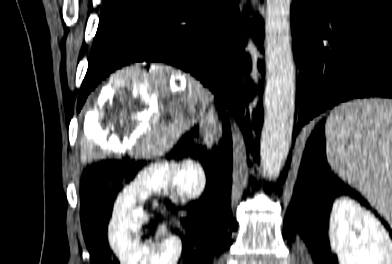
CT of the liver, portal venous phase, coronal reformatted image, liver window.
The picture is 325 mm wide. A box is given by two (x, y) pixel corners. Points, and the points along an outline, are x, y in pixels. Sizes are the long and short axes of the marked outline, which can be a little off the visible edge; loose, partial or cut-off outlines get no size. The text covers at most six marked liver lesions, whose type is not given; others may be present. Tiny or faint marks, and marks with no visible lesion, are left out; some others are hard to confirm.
- Findings: Large lobulated heterogeneous lesion in the right liver lobe.
- Appearance: Its outline is notched, as when neighboring lesions touch. A markedly hyperattenuating focus of over 300 HU lies within it at (91, 119).
- Position: (140, 97).
- Impression: Large lobulated heterogeneous lesion in the right liver lobe on this plane.